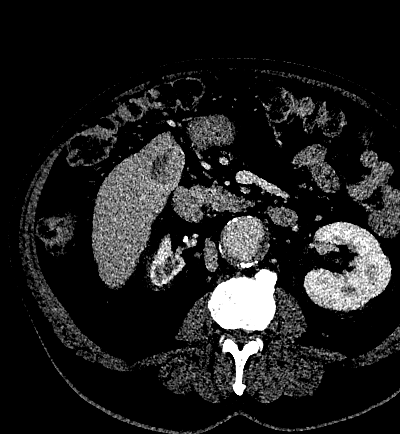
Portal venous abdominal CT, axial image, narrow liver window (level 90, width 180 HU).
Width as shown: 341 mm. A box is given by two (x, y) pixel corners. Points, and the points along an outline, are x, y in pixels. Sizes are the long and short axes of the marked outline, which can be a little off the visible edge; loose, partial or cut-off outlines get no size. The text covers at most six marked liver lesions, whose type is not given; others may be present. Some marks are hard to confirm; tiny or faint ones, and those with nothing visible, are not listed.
Hypoattenuating mass lesion in the liver. It is hypoattenuating to the liver parenchyma by about 20 HU (70 versus 90 HU). It lies at (164, 168).